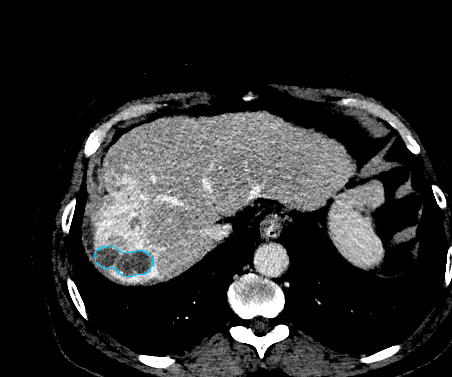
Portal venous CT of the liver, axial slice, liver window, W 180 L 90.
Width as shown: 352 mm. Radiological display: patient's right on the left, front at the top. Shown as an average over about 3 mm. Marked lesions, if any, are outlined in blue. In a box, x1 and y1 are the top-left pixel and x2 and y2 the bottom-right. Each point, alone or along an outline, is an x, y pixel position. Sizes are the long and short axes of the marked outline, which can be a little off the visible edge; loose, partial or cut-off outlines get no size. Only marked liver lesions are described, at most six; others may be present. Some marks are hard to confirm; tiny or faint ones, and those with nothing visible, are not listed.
- Findings: There is a hypoattenuating, poorly enhancing mass lesion in the right lobe, toward the back, measuring about 45 by 19 mm.
- Appearance: It measures about 55 HU against about 115 HU in the liver around it. It is well circumscribed.
- Impression: Hypoattenuating, poorly enhancing mass lesion in the right lobe, 4.5 cm on this slice.